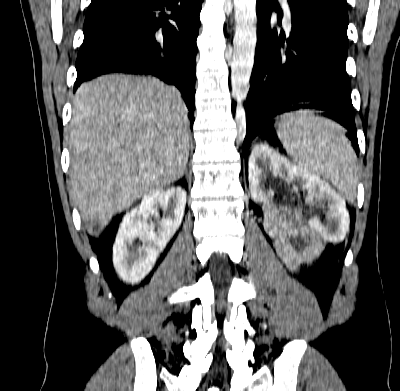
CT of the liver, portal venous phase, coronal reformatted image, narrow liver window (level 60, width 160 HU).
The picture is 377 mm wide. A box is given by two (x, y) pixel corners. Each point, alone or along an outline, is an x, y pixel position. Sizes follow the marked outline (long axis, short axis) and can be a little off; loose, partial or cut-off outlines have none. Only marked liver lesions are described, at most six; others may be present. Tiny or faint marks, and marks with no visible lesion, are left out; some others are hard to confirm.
On this image: This plane shows an ovoid hypoattenuating lesion in the right hepatic lobe, about 17 x 13 mm. It measures about 50 HU against about 80 HU in the liver around it. Its edge follows (86, 219) (97, 219) (101, 225) (99, 231) (90, 231) (90, 229) (87, 228) (84, 224) (84, 221).
Impression: Ovoid hypoattenuating lesion in the right hepatic lobe, 1.7 cm on this plane.